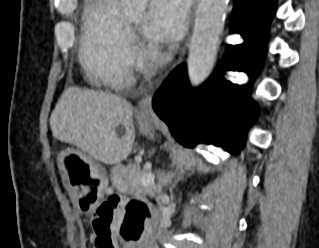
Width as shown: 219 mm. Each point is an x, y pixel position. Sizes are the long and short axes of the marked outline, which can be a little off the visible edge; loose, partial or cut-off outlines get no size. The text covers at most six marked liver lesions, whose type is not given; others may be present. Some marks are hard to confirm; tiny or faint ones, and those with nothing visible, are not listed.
Portal venous CT of the liver, sagittal reconstruction, soft-tissue window.
A hypoattenuating lesion is seen in the left liver lobe; it measures about 10 x 8 mm on this plane. It is hypoattenuating to the liver parenchyma by about 85 HU (5 versus 90 HU). It is well defined. Location on the image: (120, 130).